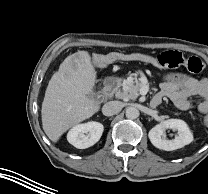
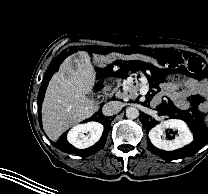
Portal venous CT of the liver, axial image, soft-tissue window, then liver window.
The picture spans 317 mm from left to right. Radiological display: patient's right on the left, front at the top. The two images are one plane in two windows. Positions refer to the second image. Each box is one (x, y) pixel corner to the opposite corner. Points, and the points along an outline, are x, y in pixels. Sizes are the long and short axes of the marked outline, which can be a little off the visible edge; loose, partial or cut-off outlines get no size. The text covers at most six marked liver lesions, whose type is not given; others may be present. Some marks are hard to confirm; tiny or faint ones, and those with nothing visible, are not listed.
An oval hypoattenuating lesion is seen in the liver; it measures about 25 x 15 mm on this slice. It measures about 75 HU against about 95 HU in the liver around it. Its bounding box is (69, 54) to (80, 69).